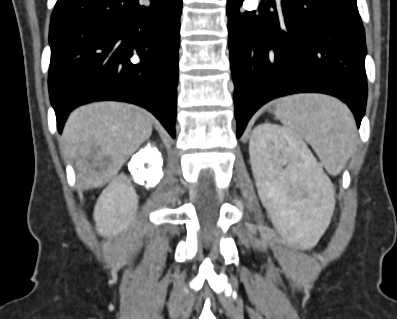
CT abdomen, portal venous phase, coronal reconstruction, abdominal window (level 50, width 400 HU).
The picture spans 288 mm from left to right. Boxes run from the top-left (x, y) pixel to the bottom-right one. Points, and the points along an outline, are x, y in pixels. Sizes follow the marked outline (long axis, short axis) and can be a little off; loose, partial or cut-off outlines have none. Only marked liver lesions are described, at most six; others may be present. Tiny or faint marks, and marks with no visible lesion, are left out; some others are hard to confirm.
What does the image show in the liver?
There is a hypoattenuating mass in the right lobe, measuring about 31 x 24 mm.
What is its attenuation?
It measures about 65 HU against about 95 HU in the liver around it.
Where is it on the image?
It lies within (77, 139) to (113, 179).